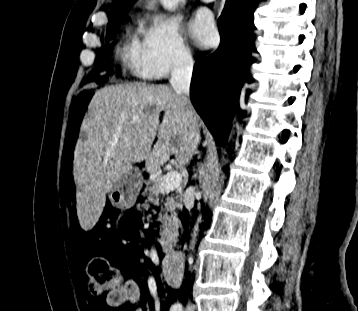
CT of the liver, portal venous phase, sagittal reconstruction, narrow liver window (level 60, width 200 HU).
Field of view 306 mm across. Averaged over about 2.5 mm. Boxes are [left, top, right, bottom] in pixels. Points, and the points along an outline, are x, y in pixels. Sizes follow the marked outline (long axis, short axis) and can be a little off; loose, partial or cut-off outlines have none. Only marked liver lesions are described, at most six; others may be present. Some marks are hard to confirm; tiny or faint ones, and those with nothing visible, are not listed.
Three focal liver lesions are marked on this plane. (1) Hypoattenuating, poorly enhancing lesion, 1.2 x 1.1 cm, in the liver, within [170, 134, 182, 147]. (2) 1.0 x 0.9 cm rounded poorly enhancing, hypoattenuating focal lesion in the left hepatic lobe, within [145, 104, 155, 114]. (3) Hypoattenuating focal lesion, 0.7 cm, in the left lobe, abutting the liver capsule, within [80, 133, 87, 140]. At this size, lesion 3 is too small to characterize. Lesion 1's attenuation is about 50 HU; the adjacent liver is about 80 HU.